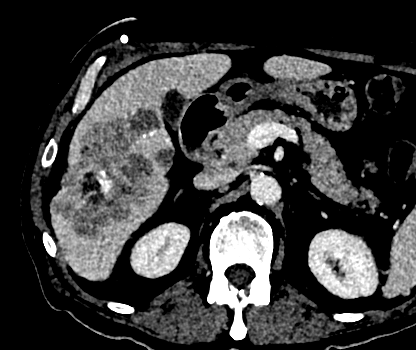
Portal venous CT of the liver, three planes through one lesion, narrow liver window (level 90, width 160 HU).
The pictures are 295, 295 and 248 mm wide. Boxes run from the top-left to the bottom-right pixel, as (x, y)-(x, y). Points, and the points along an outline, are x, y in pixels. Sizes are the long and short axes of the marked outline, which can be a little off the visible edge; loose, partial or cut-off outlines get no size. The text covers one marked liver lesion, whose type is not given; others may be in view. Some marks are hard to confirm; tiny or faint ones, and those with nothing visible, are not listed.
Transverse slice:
Lobulated hypoattenuating mass mainly in the right lobe, about 104 x 60 mm overall. It measures about 75 HU against about 110 HU in the liver around it. It enhances unevenly, from about 40 to 105 HU. Its outline is notched, as when neighboring lesions touch. Its outline runs through (140, 108) (153, 110) (161, 126) (142, 138) (137, 149) (152, 160) (159, 149) (170, 148) (172, 161) (165, 167) (153, 162) (146, 183) (148, 192) (125, 219) (110, 222) (95, 236) (78, 235) (72, 223) (54, 210) (53, 203) (79, 160) (80, 137) (93, 121) (126, 118).
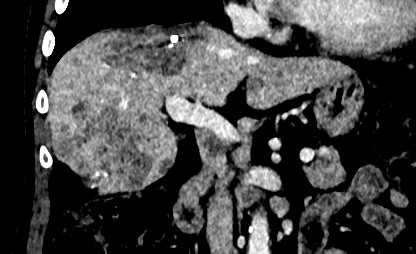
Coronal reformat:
Position: (112, 153).
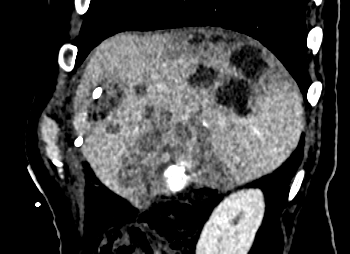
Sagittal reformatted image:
Position: (182, 147).
IMPRESSION: Lobulated hypoattenuating mass mainly in the right lobe.